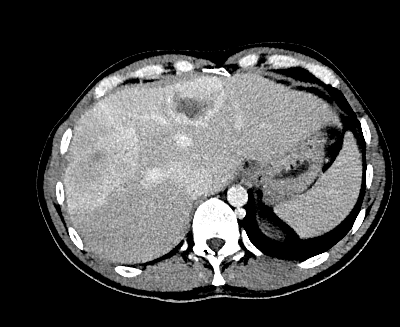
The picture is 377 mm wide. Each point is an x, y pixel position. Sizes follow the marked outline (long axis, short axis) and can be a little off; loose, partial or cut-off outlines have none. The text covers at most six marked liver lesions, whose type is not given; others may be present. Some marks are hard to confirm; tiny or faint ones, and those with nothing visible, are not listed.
CT of the upper abdomen, portal venous phase, axial slice, liver window, W 160 L 60.
Two marked liver lesions are seen on this slice. (1) Almost isoattenuating mass in the right lobe, at (97, 151). (2) Hypoattenuating mass lesion mostly in the left hepatic lobe, at (193, 107). Lesion 1 measures about 90 HU against about 95 HU in the liver around it.